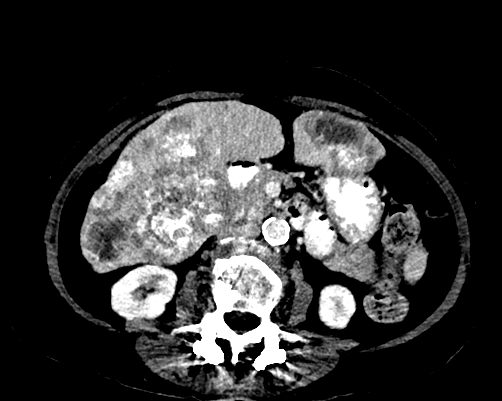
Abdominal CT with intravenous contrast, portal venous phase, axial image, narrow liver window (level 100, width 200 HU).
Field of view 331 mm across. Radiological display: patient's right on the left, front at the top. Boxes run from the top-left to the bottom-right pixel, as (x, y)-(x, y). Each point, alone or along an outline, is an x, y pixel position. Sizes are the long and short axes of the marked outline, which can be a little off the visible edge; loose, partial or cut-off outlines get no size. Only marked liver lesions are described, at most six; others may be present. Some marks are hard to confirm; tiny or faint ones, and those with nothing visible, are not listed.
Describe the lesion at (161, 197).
Large mass with heterogeneous contrast enhancement mostly in the right hepatic lobe, abutting the liver capsule. Its values run from about 65 to 200 HU.
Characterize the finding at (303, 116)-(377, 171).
Mass with heterogeneous enhancement in the left hepatic lobe, about 54 by 31 mm. It enhances only in part, measuring from about 35 to 170 HU.